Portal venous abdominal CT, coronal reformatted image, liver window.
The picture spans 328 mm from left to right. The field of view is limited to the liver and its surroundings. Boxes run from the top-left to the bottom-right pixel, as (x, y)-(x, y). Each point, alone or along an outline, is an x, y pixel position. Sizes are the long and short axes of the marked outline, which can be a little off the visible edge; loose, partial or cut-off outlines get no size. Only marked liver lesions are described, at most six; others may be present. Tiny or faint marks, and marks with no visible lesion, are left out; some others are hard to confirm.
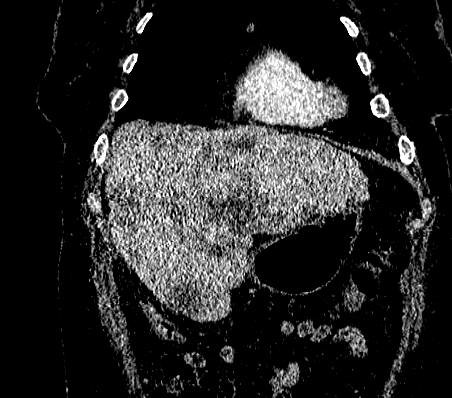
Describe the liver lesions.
This plane shows at least six marked areas, which belong to at least four liver lesions. (1a) Large hypoattenuating part mainly in the left lobe, at (221, 224). (1b) Hypoattenuating part, in the liver, subcapsular, at (128, 201). (2) Hypoattenuating, poorly enhancing mass lesion, in the liver, abutting the liver capsule, at (183, 290). (3a) Slightly hypoattenuating part, in the liver, at (155, 135). (3b) Hypoattenuating, poorly enhancing part in the left liver lobe, at (219, 160). (4) Hypoattenuating focal lesion, in the left hepatic lobe, at (307, 211). This plane passes near its edge.
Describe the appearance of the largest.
Part 1a measures about 55 HU against about 85 HU in the liver around it. It enhances only in part, measuring from about 5 to 100 HU.